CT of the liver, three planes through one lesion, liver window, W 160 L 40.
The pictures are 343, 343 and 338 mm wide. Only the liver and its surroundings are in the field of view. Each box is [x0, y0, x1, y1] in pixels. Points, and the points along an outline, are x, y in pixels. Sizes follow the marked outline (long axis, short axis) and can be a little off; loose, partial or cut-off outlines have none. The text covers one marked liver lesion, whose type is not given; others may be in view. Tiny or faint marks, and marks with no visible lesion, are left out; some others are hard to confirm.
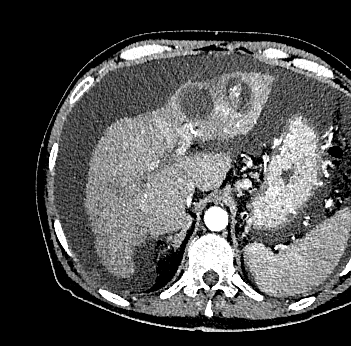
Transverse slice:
This slice shows an ovoid hypoattenuating lesion in the left hepatic lobe, about 36 by 27 mm. Its attenuation is about 30 HU; the adjacent liver is about 60 HU. Its attenuation is heterogeneous, from about 5 to 80 HU. Its bounding box is [225, 78, 252, 112].
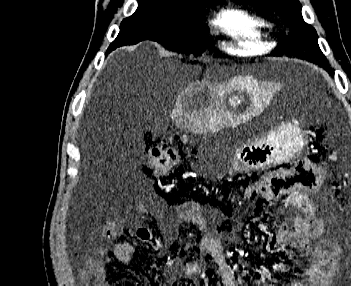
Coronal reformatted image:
28 by 26 mm. Its bounding box is [225, 89, 251, 114].
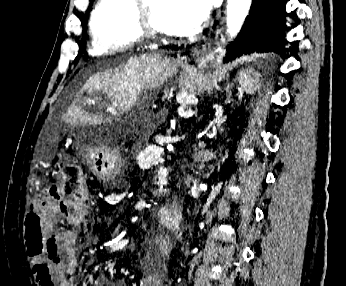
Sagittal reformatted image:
36 by 26 mm. Its bounding box is [79, 89, 113, 116].
IMPRESSION: The lesion is 2.7 x 3.6 x 2.7 cm in extent (transverse x anteroposterior x craniocaudal), about 13 mL.